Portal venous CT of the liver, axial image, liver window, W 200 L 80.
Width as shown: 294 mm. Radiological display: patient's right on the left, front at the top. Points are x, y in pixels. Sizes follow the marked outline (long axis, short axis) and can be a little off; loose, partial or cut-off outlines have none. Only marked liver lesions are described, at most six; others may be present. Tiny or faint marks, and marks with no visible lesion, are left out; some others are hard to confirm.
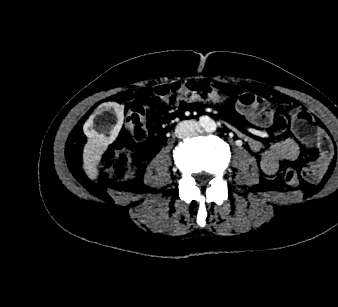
This slice shows a hypoattenuating lesion in the right liver lobe. Its attenuation is about 20 HU; the adjacent liver is about 110 HU. Its margin is well defined. It lies at (111, 118).